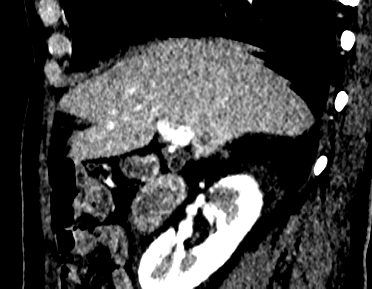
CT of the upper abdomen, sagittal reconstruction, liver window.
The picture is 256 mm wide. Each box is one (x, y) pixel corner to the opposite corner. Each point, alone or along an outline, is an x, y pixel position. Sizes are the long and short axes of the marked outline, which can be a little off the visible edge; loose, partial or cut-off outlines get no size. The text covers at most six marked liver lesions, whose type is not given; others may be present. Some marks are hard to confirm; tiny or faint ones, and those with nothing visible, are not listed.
A hypoattenuating focal lesion is seen in the right lobe; it measures about 8 mm on this plane. At this size it is too small to characterize. Position: (199, 135) to (209, 143).